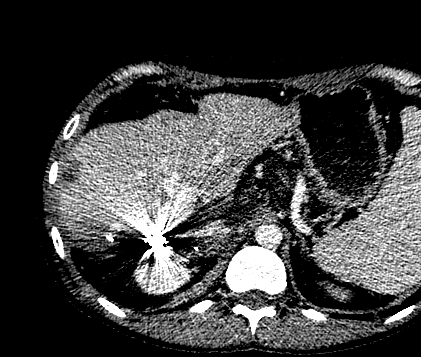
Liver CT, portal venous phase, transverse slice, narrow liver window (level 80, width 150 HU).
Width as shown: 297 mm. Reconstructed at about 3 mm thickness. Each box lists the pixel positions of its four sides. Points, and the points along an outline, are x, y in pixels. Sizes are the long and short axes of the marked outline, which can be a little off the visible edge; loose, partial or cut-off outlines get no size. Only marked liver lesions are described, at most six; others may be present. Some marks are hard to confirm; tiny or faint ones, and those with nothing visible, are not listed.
Description: There is an ovoid hypoattenuating, poorly enhancing lesion in the liver, measuring about 1.8 x 1.2 cm. It measures about 50 HU against about 90 HU in the liver around it. Its bounding box is left=60, top=160, right=79, bottom=183.
Impression: Ovoid hypoattenuating, poorly enhancing lesion, 1.8 cm, in the liver.